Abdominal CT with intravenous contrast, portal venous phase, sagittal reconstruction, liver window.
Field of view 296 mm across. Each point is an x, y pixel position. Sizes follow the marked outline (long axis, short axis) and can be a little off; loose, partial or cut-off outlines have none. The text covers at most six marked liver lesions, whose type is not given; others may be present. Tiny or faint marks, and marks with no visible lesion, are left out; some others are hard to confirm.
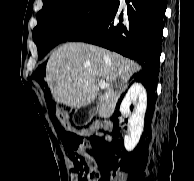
On this image: Rounded hypoattenuating focal lesion in the right hepatic lobe, about 24 by 22 mm. Its attenuation is about 65 HU; the adjacent liver is about 95 HU.
Impression: Rounded hypoattenuating focal lesion in the right hepatic lobe, up to 2.4 cm here.